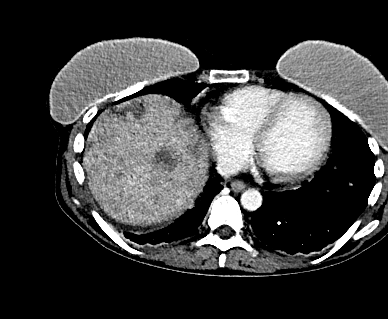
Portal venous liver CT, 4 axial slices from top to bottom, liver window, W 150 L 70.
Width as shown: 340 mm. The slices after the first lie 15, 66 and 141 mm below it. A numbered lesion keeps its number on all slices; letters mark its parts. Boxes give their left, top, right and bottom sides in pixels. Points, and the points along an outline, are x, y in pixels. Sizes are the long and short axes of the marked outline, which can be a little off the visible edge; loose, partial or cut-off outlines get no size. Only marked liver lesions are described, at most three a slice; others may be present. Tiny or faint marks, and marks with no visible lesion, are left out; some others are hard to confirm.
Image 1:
Two marked liver lesions are seen on this slice. (1) Hypoattenuating, poorly enhancing lesion, mainly in the right lobe, at (167, 159). (2) Hypoattenuating, poorly enhancing lesion, in the right lobe, at (137, 109). Lesion 1 measures about 55 HU against about 85 HU in the liver around it.
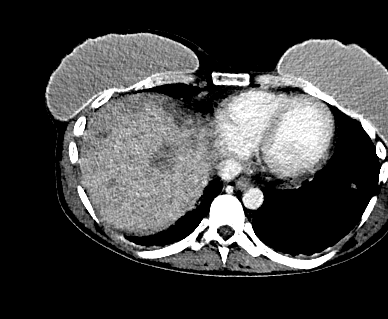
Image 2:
This slice shows at least three marked liver lesions. (1) 29 by 23 mm hypoattenuating focal lesion mainly in the right lobe, within left=150, top=143, right=177, bottom=171. (3) Hypoattenuating, poorly enhancing mass lesion in the liver, at (182, 118). This slice passes near its upper end. (4) Ovoid hypoattenuating focal lesion, 10 by 7 mm, in the right liver lobe, within left=96, top=130, right=107, bottom=137. Lesion 1 is hypoattenuating to the liver parenchyma by about 20 HU (65 versus 85 HU).
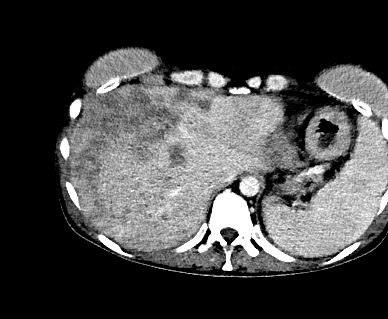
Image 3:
At least two marked liver lesions are seen on this slice. (3) Large hypoattenuating lesion mostly in the right hepatic lobe, at (148, 118). (5) 20 by 16 mm poorly enhancing, hypoattenuating focal lesion in the liver, within left=168, top=143, right=185, bottom=165. Lesion 3 is hypoattenuating to the liver parenchyma by about 20 HU (65 versus 85 HU). It could be a cluster of lesions or two adjacent lesions that have merged.
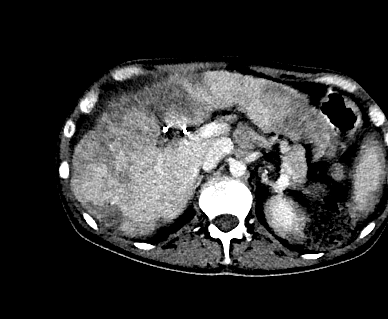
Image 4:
This slice shows at least five marked areas, which belong to at least four liver lesions. (3a) 51 by 36 mm hypoattenuating part in the liver, within left=144, top=80, right=201, bottom=121. (3b) 33 by 21 mm oval hypoattenuating, poorly enhancing part in the right lobe, within left=89, top=202, right=123, bottom=228. (6) Hypoattenuating lesion in the left liver lobe, at (191, 75). Part 3a's attenuation is about 55 HU; the adjacent liver is about 80 HU.
Summary: The scan holds more than 15 marked liver lesions in both lobes.